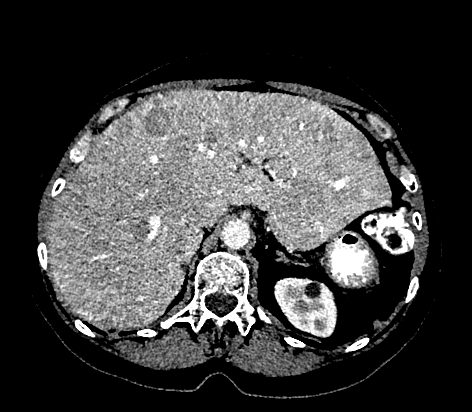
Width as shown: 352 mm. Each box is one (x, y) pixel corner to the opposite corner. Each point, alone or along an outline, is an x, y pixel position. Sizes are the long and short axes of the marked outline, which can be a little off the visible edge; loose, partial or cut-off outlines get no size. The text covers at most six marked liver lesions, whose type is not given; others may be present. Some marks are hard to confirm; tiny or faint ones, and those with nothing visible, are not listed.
Liver CT with intravenous contrast, portal venous phase, transverse slice, liver window, W 160 L 80.
Description: This slice shows at least four marked liver lesions. (1) 22 x 21 mm round hypoattenuating lesion in the liver, within (143, 107) to (171, 135). (2) 18 x 15 mm hypoattenuating lesion in the right lobe, within (130, 219) to (150, 241). (3) 11 x 9 mm hypoattenuating focal lesion in the left hepatic lobe, within (322, 122) to (333, 135). (4) Hypoattenuating focal lesion, 9 x 7 mm, in the left hepatic lobe, within (206, 130) to (215, 141). Lesion 1's attenuation is about 80 HU; the adjacent liver is about 100 HU.
Impression: Multiple liver lesions in both lobes, up to 2.2 cm here. All are hypoattenuating to the liver.